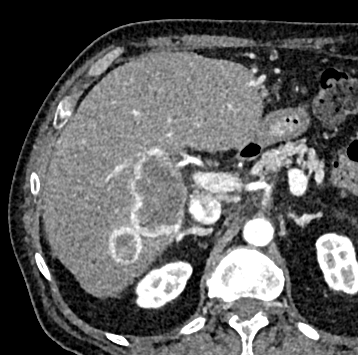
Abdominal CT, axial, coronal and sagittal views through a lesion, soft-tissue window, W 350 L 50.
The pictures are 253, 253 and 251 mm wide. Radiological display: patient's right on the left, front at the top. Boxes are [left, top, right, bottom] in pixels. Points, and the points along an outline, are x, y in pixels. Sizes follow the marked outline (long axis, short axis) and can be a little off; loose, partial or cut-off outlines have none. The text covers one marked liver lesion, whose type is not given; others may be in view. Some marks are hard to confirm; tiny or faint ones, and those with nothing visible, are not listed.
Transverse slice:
Almost isoattenuating focal lesion in the right liver lobe, posteriorly. It measures about 70 HU against about 75 HU in the liver around it. Position: (125, 246).
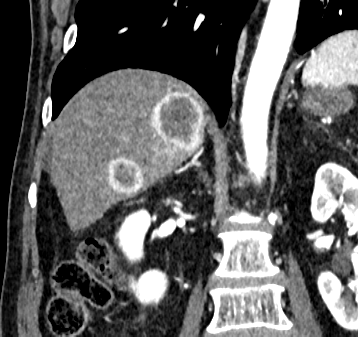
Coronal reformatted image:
Location on the image: (125, 175).
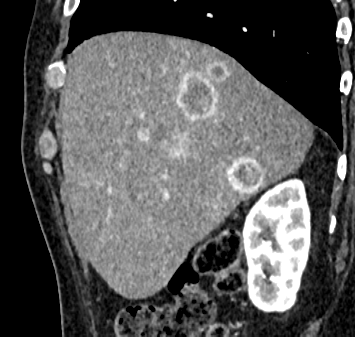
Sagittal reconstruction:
Location on the image: (247, 175).
Conclusion: Almost isoattenuating focal lesion in the right liver lobe.